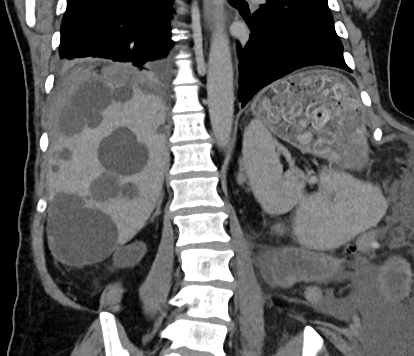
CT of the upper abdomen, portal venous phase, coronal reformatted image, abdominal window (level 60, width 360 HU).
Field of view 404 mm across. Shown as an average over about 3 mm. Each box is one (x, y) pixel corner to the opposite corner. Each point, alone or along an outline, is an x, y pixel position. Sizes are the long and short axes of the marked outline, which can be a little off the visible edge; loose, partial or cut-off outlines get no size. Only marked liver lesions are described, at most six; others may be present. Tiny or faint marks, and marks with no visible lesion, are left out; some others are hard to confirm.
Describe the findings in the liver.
There are six marked areas on this plane; they are parts of four liver lesions. (1a) 7.8 x 6.0 cm hypoattenuating part in the right lobe, subcapsular, within (48, 194) to (119, 262). (1b) Hypoattenuating part, 7.8 x 4.9 cm overall, in the right lobe, within (90, 127) to (147, 202). (1c) Hypoattenuating part in the right hepatic lobe, 8.3 x 4.0 cm overall, outline 89,76 95,76 99,78 110,87 118,86 124,80 128,80 132,86 132,96 126,101 112,100 101,112 101,119 96,126 85,126 71,135 65,135 60,130 60,116 68,103 71,94 77,89 80,83. (2) 1.6 x 1.4 cm rounded hypoattenuating lesion in the right hepatic lobe, within (56, 147) to (71, 160). (3) Hypoattenuating lesion, 0.8 cm, in the right hepatic lobe, within (52, 165) to (58, 171). (4) Hypoattenuating lesion in the liver, at (161, 130). At this size, lesion 3 is too small to characterize.
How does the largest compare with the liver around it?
Part 1a is hypoattenuating to the liver parenchyma by about 65 HU (10 versus 75 HU).